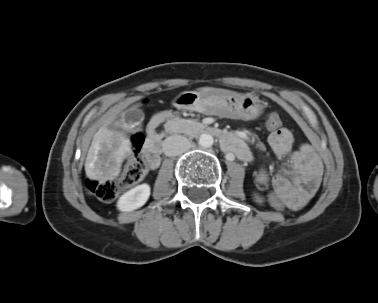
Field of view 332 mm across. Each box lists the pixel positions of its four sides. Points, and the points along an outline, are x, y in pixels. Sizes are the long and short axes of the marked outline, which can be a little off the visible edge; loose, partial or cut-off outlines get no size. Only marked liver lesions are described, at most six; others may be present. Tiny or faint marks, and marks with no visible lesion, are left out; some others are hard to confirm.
CT of the upper abdomen, portal venous phase, axial image, soft-tissue window, W 400 L 50.
On this image: Ovoid hypoattenuating lesion in the right liver lobe, subcapsular, about 43 x 29 mm. It is hypoattenuating to the liver parenchyma by about 25 HU (85 versus 110 HU). It enhances unevenly, from about 55 to 130 HU. Its bounding box is left=94, top=132, right=130, bottom=176.
Conclusion: Ovoid hypoattenuating lesion in the right liver lobe, up to 4.3 cm here.